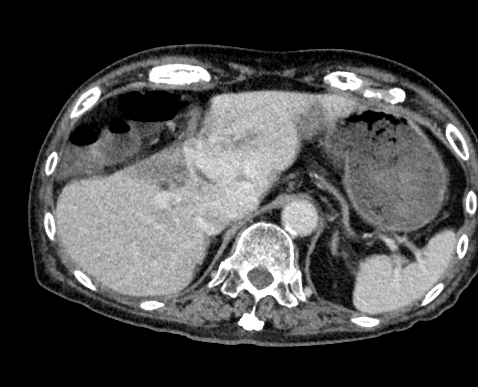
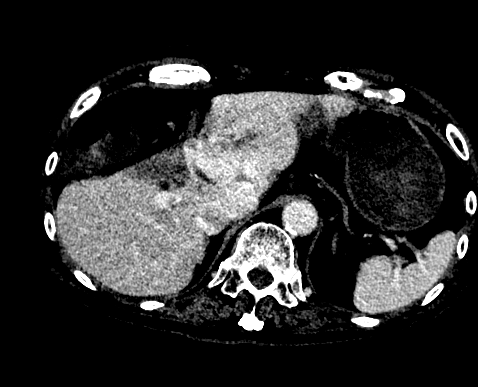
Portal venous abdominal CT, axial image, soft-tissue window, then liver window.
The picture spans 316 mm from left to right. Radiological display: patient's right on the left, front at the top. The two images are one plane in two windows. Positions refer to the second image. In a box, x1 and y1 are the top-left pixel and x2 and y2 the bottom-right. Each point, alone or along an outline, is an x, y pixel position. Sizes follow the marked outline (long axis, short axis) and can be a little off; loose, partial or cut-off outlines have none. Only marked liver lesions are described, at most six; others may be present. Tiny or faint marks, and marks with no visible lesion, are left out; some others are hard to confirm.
Description: There is a hyperattenuating lesion in the liver. It measures about 155 HU against about 130 HU in the liver around it. It enhances unevenly, from about 105 to 180 HU. Position: (234, 182).
Summary: Hyperattenuating lesion in the liver.